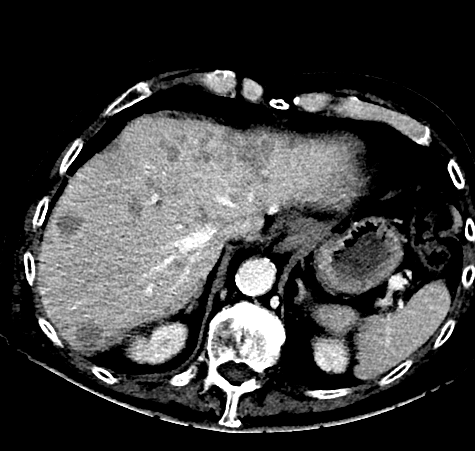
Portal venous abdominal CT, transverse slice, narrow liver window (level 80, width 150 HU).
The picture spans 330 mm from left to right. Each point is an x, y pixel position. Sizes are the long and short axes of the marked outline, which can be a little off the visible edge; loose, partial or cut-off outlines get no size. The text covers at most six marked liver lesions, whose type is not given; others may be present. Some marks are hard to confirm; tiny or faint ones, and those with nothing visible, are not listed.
- Findings: This slice shows at least six marked areas, which belong to at least five liver lesions. (1a) Lobulated hypoattenuating part in the left lobe, at (235, 149). (2) Rounded hypoattenuating focal lesion, 2.1 x 1.9 cm, in the right lobe, posteriorly, at (88, 334). (3) Hypoattenuating focal lesion, 1.9 x 1.6 cm, in the right lobe, at (68, 224). (4) Hypoattenuating lesion in the right hepatic lobe, at (135, 208). This slice passes near its upper end. (1b) Hypoattenuating part in the left lobe, at (206, 154). (5) Hypoattenuating lesion, 1.2 x 1.0 cm, in the liver, at (172, 152).
- Appearance: Part 1a measures about 85 HU against about 105 HU in the liver around it. Its outline is notched, as when neighboring lesions touch.
- Impression: Multiple liver lesions in both lobes. All are hypoattenuating to the liver.